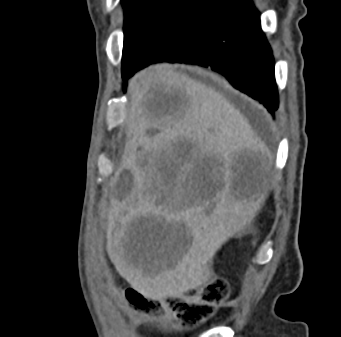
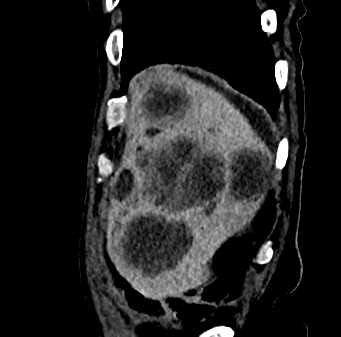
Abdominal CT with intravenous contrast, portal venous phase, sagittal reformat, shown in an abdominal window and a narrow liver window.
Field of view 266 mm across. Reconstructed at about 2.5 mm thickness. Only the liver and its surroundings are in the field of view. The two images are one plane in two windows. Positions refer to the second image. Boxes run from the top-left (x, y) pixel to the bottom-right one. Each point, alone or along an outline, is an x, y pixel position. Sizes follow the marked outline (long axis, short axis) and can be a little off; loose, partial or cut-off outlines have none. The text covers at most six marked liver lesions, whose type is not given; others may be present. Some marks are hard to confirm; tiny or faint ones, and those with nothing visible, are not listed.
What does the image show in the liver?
This plane shows at least four marked areas that join into one lesion outside it. (1a) Lobulated hypoattenuating, poorly enhancing part in the right lobe, 12.9 x 6.1 cm overall, within (109, 137) to (271, 214). (1b) 6.2 x 5.2 cm hypoattenuating part in the right hepatic lobe, within (113, 211) to (191, 277). (1c) Poorly enhancing, hypoattenuating part in the right lobe, at (163, 105). (1d) Hypoattenuating part, in the right liver lobe, at (125, 212).
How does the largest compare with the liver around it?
Part 1a is hypoattenuating to the liver parenchyma by about 40 HU (40 versus 80 HU). It could be a cluster of lesions or two adjacent lesions that have merged.